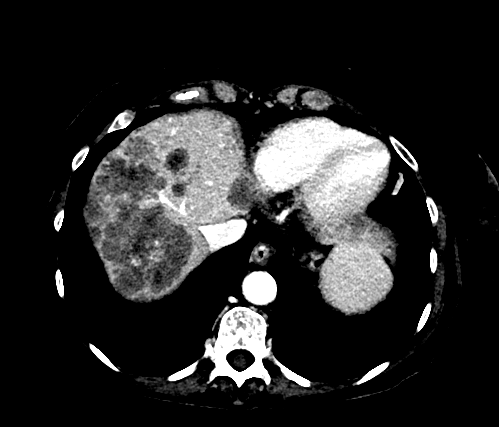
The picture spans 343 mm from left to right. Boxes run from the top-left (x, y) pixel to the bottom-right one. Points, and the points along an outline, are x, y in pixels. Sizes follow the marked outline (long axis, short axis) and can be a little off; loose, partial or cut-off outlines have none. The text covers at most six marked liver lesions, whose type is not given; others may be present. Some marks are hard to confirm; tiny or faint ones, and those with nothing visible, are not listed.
CT abdomen, axial slice, liver window.
One marked liver lesion appears as four separate parts on this slice. (1a) Lobulated hypoattenuating part, 108 x 64 mm overall, mainly in the right lobe, outline 133,137 143,138 155,148 157,167 167,181 140,204 163,205 194,239 178,278 157,292 127,293 119,287 101,248 104,220 87,215 101,164. (1b) 25 x 20 mm hypoattenuating part in the left hepatic lobe, outline 240,177 253,178 256,181 260,194 244,208 236,209 228,201 227,195 233,182. (1c) Hypoattenuating part in the liver, 34 x 17 mm overall, outline 178,148 185,150 188,155 187,166 183,173 179,176 179,178 185,183 185,191 181,196 174,195 171,190 172,184 178,178 168,172 163,166 167,154. (1d) Hypoattenuating part in the left lobe, at (353, 222). Part 1a's attenuation is about 85 HU; the adjacent liver is about 140 HU. Its attenuation is heterogeneous, from about 60 to 120 HU. Its outline is notched, as when neighboring lesions touch.